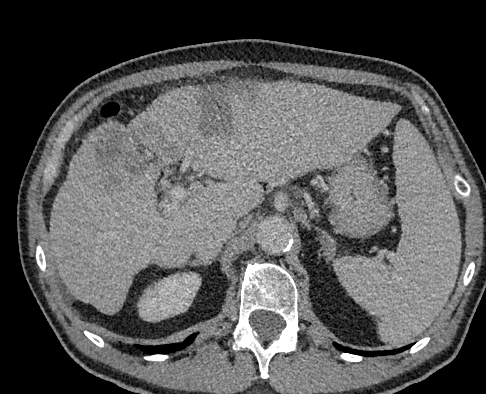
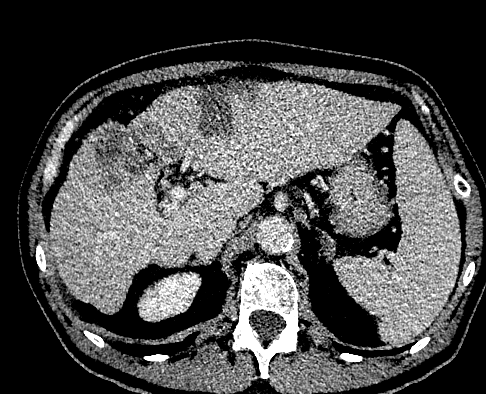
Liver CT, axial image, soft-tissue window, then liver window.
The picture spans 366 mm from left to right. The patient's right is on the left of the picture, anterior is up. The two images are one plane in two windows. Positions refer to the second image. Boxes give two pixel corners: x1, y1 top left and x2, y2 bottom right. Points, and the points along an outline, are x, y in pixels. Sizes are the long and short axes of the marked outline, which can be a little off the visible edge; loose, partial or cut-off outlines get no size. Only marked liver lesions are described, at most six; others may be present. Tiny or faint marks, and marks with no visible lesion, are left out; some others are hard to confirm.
This slice shows three marked areas that join into one lesion outside it. (1a) Large hypoattenuating part mainly in the right lobe, at (117, 148). (1b) Hypoattenuating part, 5.4 x 3.9 cm overall, mainly in the left lobe, outline 237,82 246,82 253,84 254,92 256,95 255,97 252,99 245,92 240,94 236,92 231,92 228,96 232,126 231,134 224,137 217,135 204,136 198,128 200,115 200,109 196,99 198,91 201,88 224,87. (1c) 1.0 x 0.8 cm hypoattenuating part in the right liver lobe, outline 111,174 119,176 121,180 118,184 111,184 108,182 108,178. Part 1a is hypoattenuating to the liver parenchyma by about 30 HU (45 versus 75 HU). It could be a cluster of lesions or two adjacent lesions that have merged.